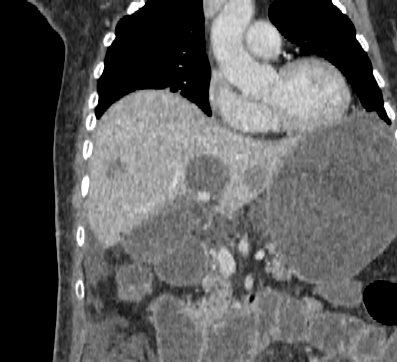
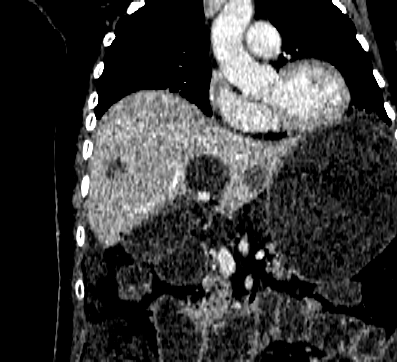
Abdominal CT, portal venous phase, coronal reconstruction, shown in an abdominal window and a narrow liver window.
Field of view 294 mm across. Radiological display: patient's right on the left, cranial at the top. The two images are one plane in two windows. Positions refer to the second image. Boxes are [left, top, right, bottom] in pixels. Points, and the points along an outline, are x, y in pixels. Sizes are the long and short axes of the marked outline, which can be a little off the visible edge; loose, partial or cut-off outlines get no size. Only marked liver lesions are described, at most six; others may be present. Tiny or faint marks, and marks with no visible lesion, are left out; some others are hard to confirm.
FINDINGS: Three focal liver lesions are marked on this plane. (1) 34 by 29 mm round hypoattenuating lesion in the liver, within [184, 157, 228, 194]. (2) Hypoattenuating, poorly enhancing lesion, 19 by 18 mm, in the left lobe, within [245, 165, 268, 188]. (3) 18 by 17 mm hypoattenuating, poorly enhancing lesion in the right lobe, within [106, 159, 126, 180]. Lesion 1 is hypoattenuating to the liver parenchyma by about 80 HU (15 versus 95 HU). It is well defined.
Conclusion: Three liver lesions in both lobes, the largest 3.4 cm on this plane. All are hypoattenuating to the liver.